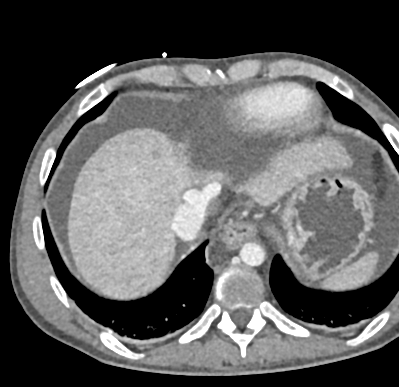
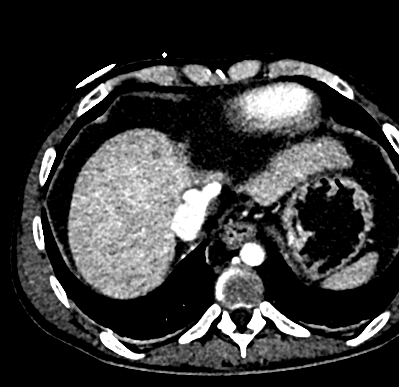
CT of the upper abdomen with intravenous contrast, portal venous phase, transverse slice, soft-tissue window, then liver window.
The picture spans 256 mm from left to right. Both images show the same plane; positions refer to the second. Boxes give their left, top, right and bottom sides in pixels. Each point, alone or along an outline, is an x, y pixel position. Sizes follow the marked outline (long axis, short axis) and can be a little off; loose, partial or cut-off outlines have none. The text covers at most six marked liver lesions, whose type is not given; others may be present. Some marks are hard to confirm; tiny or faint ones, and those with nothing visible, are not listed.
This slice shows a hypoattenuating lesion in the liver, about 8 mm. It is too small to characterize. Location on the image: left=151, top=148, right=162, bottom=158.